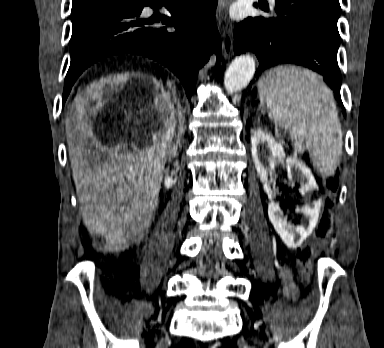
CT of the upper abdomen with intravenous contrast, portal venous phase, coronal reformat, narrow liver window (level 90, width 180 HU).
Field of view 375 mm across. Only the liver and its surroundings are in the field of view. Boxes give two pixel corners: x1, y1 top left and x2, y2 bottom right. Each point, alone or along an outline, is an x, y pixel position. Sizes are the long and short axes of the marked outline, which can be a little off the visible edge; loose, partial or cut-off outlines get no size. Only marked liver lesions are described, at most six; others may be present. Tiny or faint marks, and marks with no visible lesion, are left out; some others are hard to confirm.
This plane shows at least two marked liver lesions. (1) Large hypoattenuating mass lesion, in the right hepatic lobe, at (122, 112). (2) Hypoattenuating lesion, 14 by 12 mm, in the right lobe, within x1=93 y1=233 x2=104 y2=245. Lesion 1 measures about 35 HU against about 80 HU in the liver around it. It enhances only in part, measuring from about 15 to 85 HU.